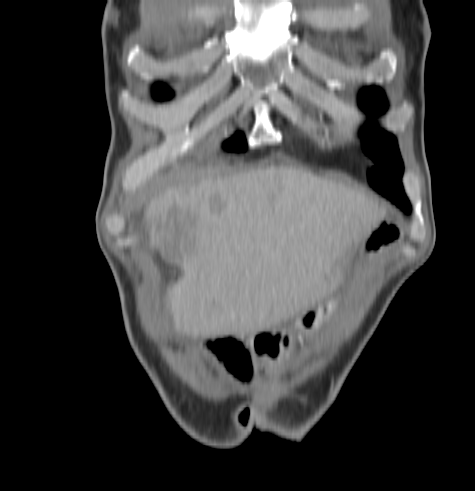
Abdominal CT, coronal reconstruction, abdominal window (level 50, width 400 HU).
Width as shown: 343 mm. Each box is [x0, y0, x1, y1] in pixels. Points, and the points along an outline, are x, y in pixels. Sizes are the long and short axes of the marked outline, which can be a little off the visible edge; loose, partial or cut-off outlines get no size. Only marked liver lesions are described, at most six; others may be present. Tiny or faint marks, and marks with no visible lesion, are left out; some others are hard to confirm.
On this image: This plane shows at least two marked liver lesions. (1) Oval hypoattenuating mass, 38 by 28 mm, in the liver, outline 173,204 177,204 178,208 189,208 190,211 197,214 197,241 195,248 192,248 191,252 181,252 180,255 169,255 168,252 165,252 161,235 158,231 159,225 164,220 168,208 172,208. (2) Oval hypoattenuating lesion, 15 by 11 mm, in the left hepatic lobe, outline 212,194 219,194 221,200 223,201 221,213 212,213 212,211 210,210 209,201. Lesion 1's attenuation is about 65 HU; the adjacent liver is about 90 HU.
Summary: Multiple liver lesions, up to 3.8 cm here.